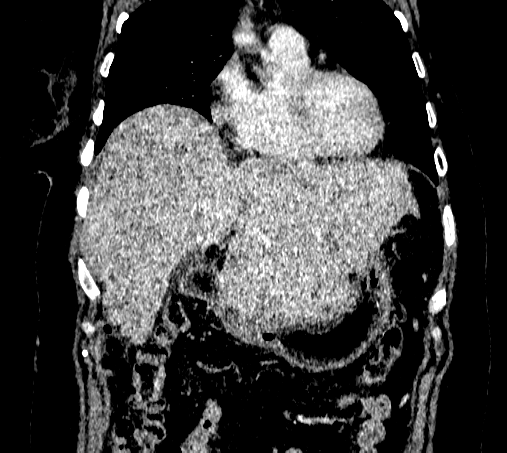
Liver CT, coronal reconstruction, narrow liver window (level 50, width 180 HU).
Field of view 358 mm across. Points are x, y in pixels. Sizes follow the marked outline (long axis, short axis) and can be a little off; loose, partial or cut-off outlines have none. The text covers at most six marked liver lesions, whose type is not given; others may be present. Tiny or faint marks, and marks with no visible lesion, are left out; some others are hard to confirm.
There is a hypoattenuating lesion in the liver, measuring about 0.7 cm. It is too small to characterize. Position: (182, 149).